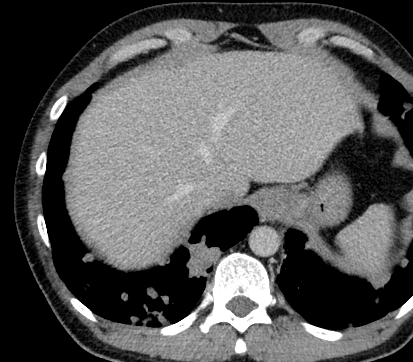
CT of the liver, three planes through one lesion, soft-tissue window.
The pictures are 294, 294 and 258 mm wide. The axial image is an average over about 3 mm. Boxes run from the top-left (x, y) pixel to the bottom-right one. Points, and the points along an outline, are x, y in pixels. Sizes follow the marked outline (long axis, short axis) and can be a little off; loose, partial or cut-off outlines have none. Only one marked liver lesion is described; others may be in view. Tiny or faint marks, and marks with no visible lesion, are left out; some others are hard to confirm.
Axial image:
A hypoattenuating lesion is seen in the liver, subcapsular. It measures about 55 HU against about 90 HU in the liver around it. Location on the image: (229, 198).
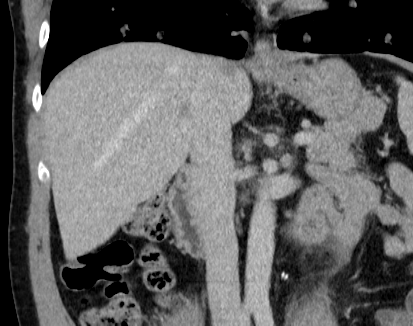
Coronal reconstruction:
12 x 11 mm. It lies within (221, 62) to (237, 76).
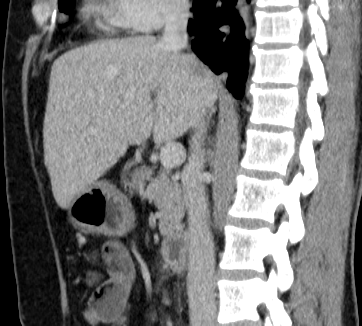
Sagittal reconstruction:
13 x 10 mm. It lies within (190, 62) to (206, 78).
Impression: Hypoattenuating lesion in the liver.